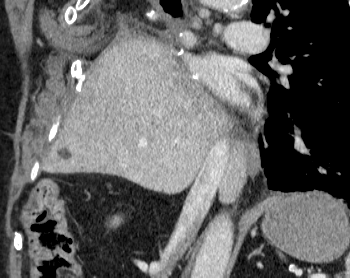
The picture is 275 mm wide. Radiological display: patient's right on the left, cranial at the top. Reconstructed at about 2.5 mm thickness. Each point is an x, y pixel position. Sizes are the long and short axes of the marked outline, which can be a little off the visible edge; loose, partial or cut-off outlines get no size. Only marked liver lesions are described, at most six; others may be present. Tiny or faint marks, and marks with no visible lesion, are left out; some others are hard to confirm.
Liver CT with intravenous contrast, portal venous phase, coronal reformatted image, soft-tissue window.
Description: Hypoattenuating focal lesion in the liver, about 12 x 9 mm. It is hypoattenuating to the liver parenchyma by about 105 HU (10 versus 115 HU). It is well defined. It lies at (63, 153).
Summary: Hypoattenuating focal lesion in the liver, 1.2 cm on this plane.